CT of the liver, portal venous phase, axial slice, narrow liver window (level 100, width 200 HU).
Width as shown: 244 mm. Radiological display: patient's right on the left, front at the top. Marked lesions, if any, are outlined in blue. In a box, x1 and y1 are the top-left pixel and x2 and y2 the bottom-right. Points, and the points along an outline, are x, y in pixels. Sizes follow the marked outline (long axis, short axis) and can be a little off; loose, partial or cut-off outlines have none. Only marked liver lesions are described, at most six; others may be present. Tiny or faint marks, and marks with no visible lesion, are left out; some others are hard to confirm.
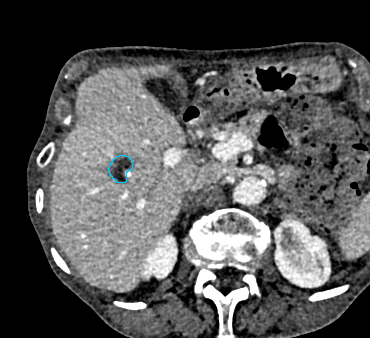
FINDINGS: There is a poorly enhancing, hypoattenuating lesion in the right liver lobe, measuring about 17 by 14 mm. It is hypoattenuating to the liver parenchyma by about 75 HU (45 versus 120 HU).
Summary: Poorly enhancing, hypoattenuating lesion in the right liver lobe, 1.7 cm on this slice.